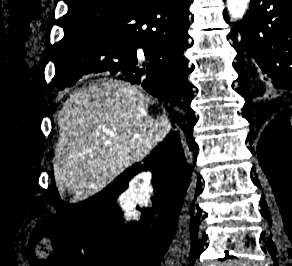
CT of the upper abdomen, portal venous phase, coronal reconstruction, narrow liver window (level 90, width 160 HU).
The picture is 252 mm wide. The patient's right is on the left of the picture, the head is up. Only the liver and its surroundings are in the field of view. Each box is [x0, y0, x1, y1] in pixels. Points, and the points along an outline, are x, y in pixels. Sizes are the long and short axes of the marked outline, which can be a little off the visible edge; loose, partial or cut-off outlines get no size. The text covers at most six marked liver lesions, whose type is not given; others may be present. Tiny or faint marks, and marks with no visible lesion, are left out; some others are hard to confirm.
- Findings: Two focal liver lesions are marked on this plane. (1) Round hypoattenuating focal lesion, 14 by 14 mm, in the right liver lobe, within [147, 103, 163, 118]. (2) 12 by 12 mm hypoattenuating focal lesion in the right liver lobe, within [62, 188, 74, 201].
- Appearance: Lesion 1's attenuation is about 15 HU; the adjacent liver is about 110 HU.
- Impression: Multiple liver lesions in the right lobe, up to 1.4 cm here.